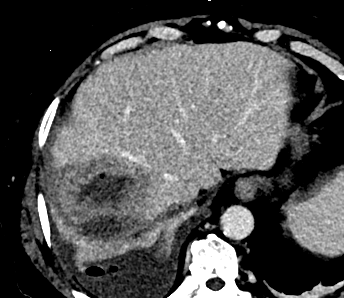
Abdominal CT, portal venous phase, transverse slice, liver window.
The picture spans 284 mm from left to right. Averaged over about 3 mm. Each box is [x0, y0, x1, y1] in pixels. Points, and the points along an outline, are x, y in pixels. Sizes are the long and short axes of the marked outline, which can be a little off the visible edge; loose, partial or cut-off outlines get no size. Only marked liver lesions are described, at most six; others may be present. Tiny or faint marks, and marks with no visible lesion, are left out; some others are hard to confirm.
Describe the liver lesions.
Hypoattenuating lesion in the right hepatic lobe, about 89 by 73 mm.
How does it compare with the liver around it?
It is hypoattenuating to the liver parenchyma by about 35 HU (60 versus 95 HU). It enhances only in part, measuring from about 20 to 85 HU.
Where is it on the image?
Its edge follows 101,155 121,157 140,165 149,173 152,181 152,192 148,200 148,206 142,226 134,232 123,233 107,240 89,238 81,234 75,228 67,225 61,219 55,217 48,193 48,179 52,167 59,167 68,163 84,161.